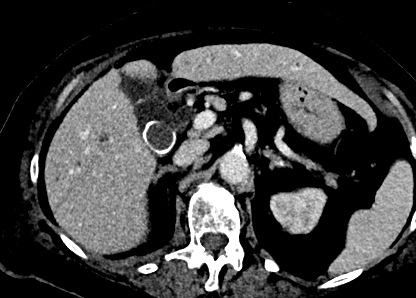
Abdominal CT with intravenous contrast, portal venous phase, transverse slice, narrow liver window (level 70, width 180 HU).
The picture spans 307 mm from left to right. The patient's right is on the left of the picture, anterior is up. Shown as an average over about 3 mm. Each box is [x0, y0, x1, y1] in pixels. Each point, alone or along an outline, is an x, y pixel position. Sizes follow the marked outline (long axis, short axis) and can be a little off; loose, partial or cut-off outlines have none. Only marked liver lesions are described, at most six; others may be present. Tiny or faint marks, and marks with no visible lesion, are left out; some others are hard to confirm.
There is a hypoattenuating lesion in the right liver lobe, measuring about 6 mm. Its bounding box is [100, 135, 107, 141].